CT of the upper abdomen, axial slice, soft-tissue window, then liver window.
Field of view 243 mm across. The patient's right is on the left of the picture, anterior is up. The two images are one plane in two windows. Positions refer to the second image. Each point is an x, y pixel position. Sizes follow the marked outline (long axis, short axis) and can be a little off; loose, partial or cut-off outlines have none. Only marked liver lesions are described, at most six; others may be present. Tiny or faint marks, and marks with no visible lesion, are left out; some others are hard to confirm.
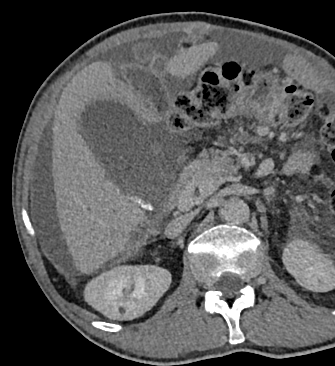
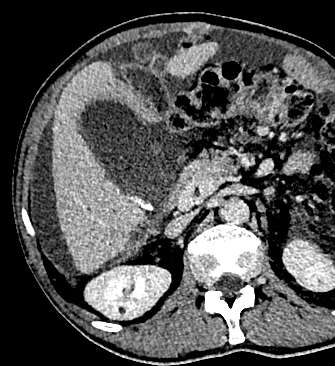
On this image: There is a hypoattenuating focal lesion in the right hepatic lobe. It measures about 30 HU against about 70 HU in the liver around it. Position: (141, 232).
Impression: Hypoattenuating focal lesion in the right hepatic lobe on this slice.